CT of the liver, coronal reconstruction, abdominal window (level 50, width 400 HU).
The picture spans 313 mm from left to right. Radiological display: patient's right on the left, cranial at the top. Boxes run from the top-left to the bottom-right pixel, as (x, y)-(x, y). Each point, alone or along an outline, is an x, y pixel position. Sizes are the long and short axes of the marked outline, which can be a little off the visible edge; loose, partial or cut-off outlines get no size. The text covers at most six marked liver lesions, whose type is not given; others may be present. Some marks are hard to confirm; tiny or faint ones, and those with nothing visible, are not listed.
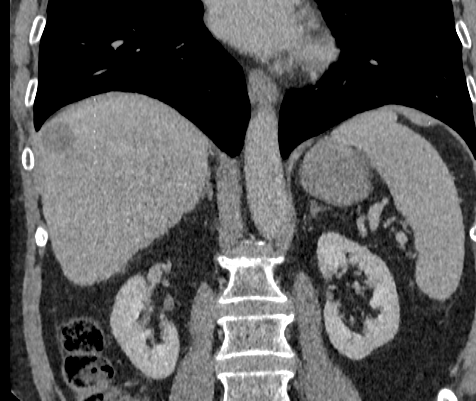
On this image: A rounded hypoattenuating lesion is seen in the right liver lobe; it measures about 22 by 21 mm on this plane. It measures about 50 HU against about 85 HU in the liver around it. Outline: (54, 123) (64, 123) (69, 126) (73, 135) (71, 149) (67, 152) (63, 152) (62, 154) (48, 151) (43, 145) (43, 131) (47, 126) (53, 125).
Impression: Rounded hypoattenuating lesion, 2.2 cm, in the right liver lobe.